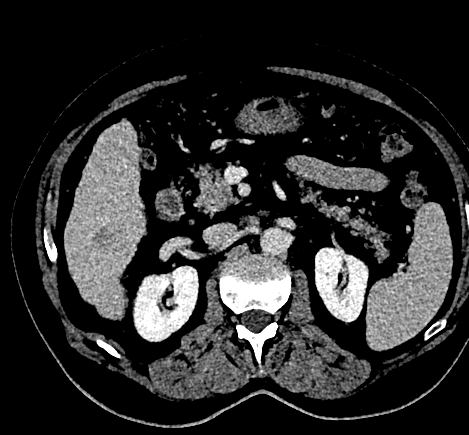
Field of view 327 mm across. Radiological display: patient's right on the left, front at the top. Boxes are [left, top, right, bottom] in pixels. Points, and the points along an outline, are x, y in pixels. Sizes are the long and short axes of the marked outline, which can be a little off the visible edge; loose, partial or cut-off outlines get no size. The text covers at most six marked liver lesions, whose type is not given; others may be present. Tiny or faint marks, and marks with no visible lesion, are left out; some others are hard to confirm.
Portal venous abdominal CT, transverse slice, liver window, W 180 L 70.
Description: A hypoattenuating lesion is seen in the right liver lobe; it measures about 18 by 15 mm on this slice. It measures about 70 HU against about 95 HU in the liver around it. Location on the image: [93, 227, 118, 248].
Impression: Hypoattenuating lesion in the right liver lobe, up to 1.8 cm here.